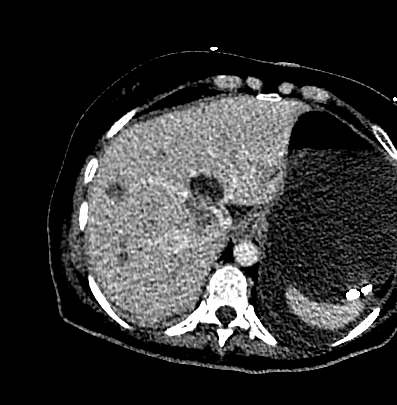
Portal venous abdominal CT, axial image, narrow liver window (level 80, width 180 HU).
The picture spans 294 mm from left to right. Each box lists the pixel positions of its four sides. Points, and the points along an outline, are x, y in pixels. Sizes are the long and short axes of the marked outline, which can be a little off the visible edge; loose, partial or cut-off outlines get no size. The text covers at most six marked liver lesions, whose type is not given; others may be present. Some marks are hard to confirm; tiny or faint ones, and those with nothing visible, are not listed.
Description: Four focal liver lesions are marked on this slice. (1) 40 x 26 mm hypoattenuating mass in the liver, within left=185, top=175, right=223, bottom=228. (2) Poorly enhancing, hypoattenuating focal lesion, 15 x 12 mm, in the right lobe, within left=106, top=183, right=125, bottom=199. (3) Poorly enhancing, hypoattenuating lesion in the right hepatic lobe, at (122, 255). (4) Hypoattenuating lesion in the left hepatic lobe, at (262, 169). It is larger on the slices below. Lesion 1 is hypoattenuating to the liver parenchyma by about 50 HU (45 versus 95 HU). It enhances only in part, measuring from about 0 to 85 HU.
IMPRESSION: Four liver lesions in both lobes, the largest 4.0 cm on this slice. All are hypoattenuating to the liver.